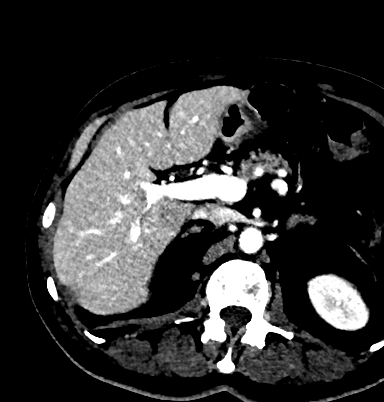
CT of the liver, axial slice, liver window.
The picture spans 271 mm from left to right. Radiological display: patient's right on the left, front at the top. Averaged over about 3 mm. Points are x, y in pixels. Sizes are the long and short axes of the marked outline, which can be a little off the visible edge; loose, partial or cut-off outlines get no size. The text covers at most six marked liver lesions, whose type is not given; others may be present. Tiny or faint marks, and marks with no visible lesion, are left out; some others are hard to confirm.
FINDINGS: A faintly hypoattenuating lesion is seen mainly in the right lobe; it measures about 2.1 x 1.9 cm on this slice. It measures about 100 HU against about 115 HU in the liver around it. Location on the image: (171, 214).
Summary: Faintly hypoattenuating lesion mainly in the right lobe, up to 2.1 cm here.